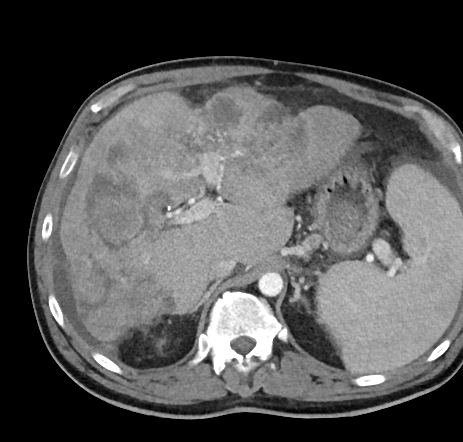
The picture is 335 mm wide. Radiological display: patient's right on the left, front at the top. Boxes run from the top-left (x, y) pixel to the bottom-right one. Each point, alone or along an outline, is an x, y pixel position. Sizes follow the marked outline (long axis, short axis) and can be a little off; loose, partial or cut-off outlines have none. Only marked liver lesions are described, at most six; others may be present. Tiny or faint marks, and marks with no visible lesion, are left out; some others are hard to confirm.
CT of the upper abdomen, axial image, soft-tissue window, W 350 L 50.
FINDINGS: This slice shows five marked areas, which belong to two liver lesions. (1a) Large hypoattenuating part in the right liver lobe, at (102, 295). (1b) Large hypoattenuating part mainly in the right lobe, at (115, 211). (1c) Hypoattenuating part in the left lobe, at (279, 139). (2) Rounded hypoattenuating lesion, 29 x 25 mm, in the left lobe, within (203, 97) to (242, 130). (1d) Rounded hypoattenuating part, 19 x 16 mm, in the right liver lobe, within (106, 143) to (128, 166). Part 1a is hypoattenuating to the liver parenchyma by about 20 HU (60 versus 80 HU).
IMPRESSION: Multiple liver lesions in both lobes. All are hypoattenuating to the liver.